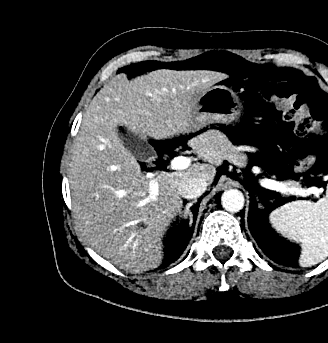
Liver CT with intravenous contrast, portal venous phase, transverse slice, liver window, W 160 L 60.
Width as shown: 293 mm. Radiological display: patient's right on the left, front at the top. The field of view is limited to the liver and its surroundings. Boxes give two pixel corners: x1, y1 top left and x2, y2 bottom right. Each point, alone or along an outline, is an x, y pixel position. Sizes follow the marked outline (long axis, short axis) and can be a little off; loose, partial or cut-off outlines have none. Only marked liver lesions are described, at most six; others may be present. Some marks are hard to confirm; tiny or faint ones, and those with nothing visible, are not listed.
This slice shows a hypoattenuating lesion in the right liver lobe, about 9 x 7 mm. Its bounding box is x1=137 y1=222 x2=146 y2=229.